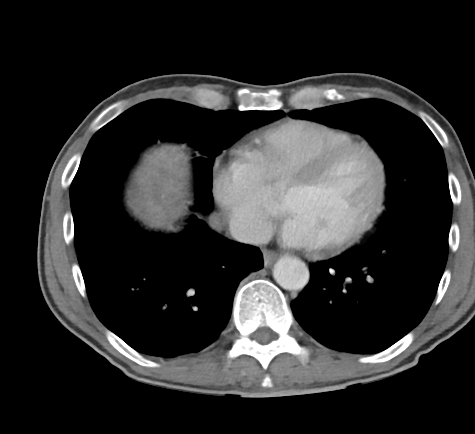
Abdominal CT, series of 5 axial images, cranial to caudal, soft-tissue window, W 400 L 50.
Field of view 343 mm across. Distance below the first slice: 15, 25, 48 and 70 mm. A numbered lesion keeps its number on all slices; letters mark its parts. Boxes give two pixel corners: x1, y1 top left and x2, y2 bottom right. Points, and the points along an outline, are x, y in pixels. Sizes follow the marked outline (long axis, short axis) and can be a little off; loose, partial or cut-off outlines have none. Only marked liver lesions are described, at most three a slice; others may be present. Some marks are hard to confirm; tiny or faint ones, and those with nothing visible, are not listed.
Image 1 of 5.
(1) A hypoattenuating mass lesion is seen in the liver. This slice passes near its upper end. It measures about 45 HU against about 100 HU in the liver around it. Position: (161, 171).
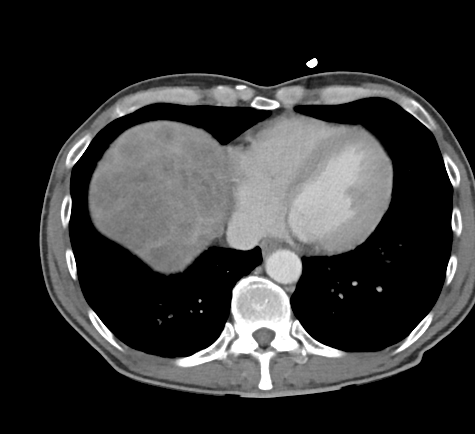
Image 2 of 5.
(1) A large heterogeneous lesion is seen mostly in the right hepatic lobe, subcapsular. Location on the image: (153, 198).
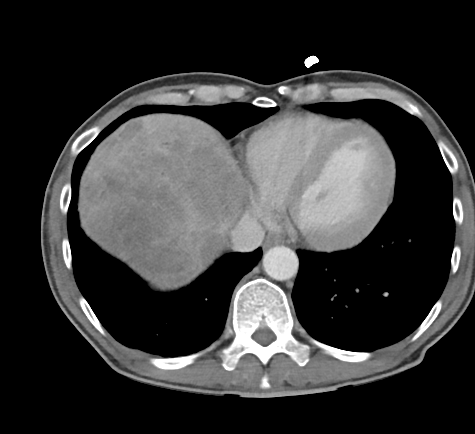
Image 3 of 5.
(1) There is a large hypoattenuating mass in the liver. It measures about 60 HU against about 80 HU in the liver around it. It may consist of adjoining lesions. Position: (146, 199).
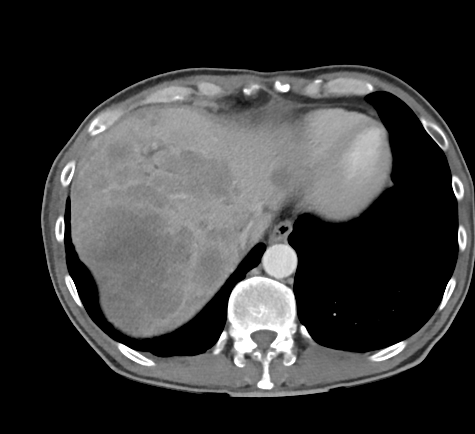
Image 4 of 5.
There are at least seven marked areas on this slice; they are parts of at least four liver lesions. (1a) Large hypoattenuating part, mainly in the right lobe, at (142, 261). (1b) Hypoattenuating part, 32 by 24 mm, in the liver, within x1=192 y1=244 x2=225 y2=287. (1c) Faintly hypoattenuating part, in the right liver lobe, at (120, 155). Part 1a is hypoattenuating to the liver parenchyma by about 35 HU (50 versus 85 HU). Its attenuation is heterogeneous, from about 25 to 80 HU.
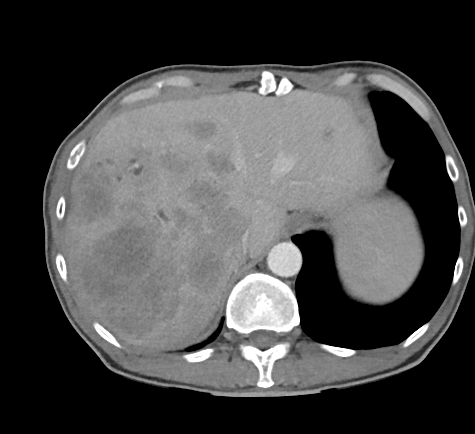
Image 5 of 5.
There are four marked areas on this slice; they are parts of three liver lesions. (1a) Large hypoattenuating part, mainly in the right lobe, at (131, 273). (1b) 42 by 27 mm oval hypoattenuating part in the right liver lobe, within x1=75 y1=164 x2=113 y2=221. (2) Hypoattenuating lesion, 20 by 14 mm, mainly in the left lobe, within x1=188 y1=121 x2=215 y2=140. Part 1a measures about 60 HU against about 85 HU in the liver around it. Its outline is notched, as when neighboring lesions touch.
Summary: Marked liver lesions in both lobes, with areas that join one another between slices.